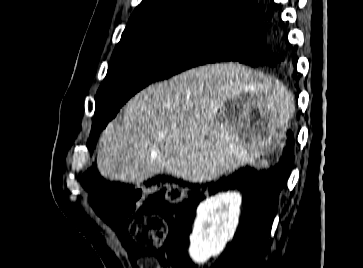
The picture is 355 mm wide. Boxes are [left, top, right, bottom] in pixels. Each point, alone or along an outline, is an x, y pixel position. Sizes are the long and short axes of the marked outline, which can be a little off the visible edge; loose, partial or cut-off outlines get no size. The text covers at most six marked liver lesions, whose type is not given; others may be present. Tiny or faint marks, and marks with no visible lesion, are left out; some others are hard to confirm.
Portal venous abdominal CT, sagittal reformat, narrow liver window (level 80, width 160 HU).
FINDINGS: This plane shows a large lobulated hypoattenuating mass in the right lobe. It is hypoattenuating to the liver parenchyma by about 30 HU (75 versus 105 HU). Its outline is notched, as when neighboring lesions touch. It lies at (244, 114).
Summary: Large lobulated hypoattenuating mass in the right lobe.